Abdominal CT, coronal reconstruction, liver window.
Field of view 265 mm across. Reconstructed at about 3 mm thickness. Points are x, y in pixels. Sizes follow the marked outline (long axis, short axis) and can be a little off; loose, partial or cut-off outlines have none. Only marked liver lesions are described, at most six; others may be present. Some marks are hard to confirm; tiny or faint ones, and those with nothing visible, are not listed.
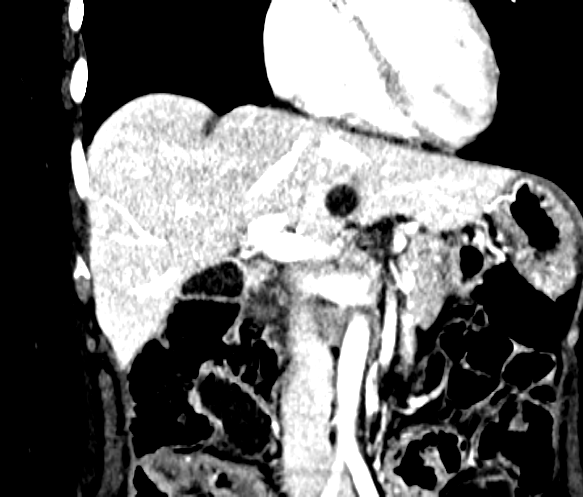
{"findings": "There is a round hypoattenuating focal lesion in the liver, measuring about 17 by 15 mm.", "appearance": "It measures about 40 HU against about 195 HU in the liver around it. It is well defined.", "impression": "Round hypoattenuating focal lesion in the liver, up to 1.7 cm here."}